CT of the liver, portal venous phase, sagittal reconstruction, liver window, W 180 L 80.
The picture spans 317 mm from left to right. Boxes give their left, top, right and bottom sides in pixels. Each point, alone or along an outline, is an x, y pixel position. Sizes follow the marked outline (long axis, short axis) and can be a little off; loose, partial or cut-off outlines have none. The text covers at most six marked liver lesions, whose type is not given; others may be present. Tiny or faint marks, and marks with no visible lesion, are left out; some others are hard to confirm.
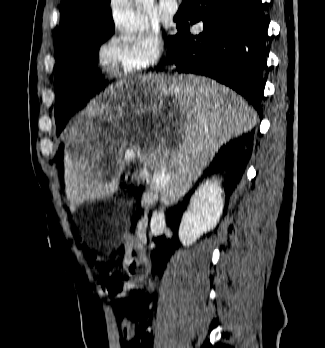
A large lobulated hypoattenuating, poorly enhancing mass is seen in the liver. It is hypoattenuating to the liver parenchyma by about 35 HU (50 versus 85 HU). It may consist of adjoining lesions. It lies at (134, 113).